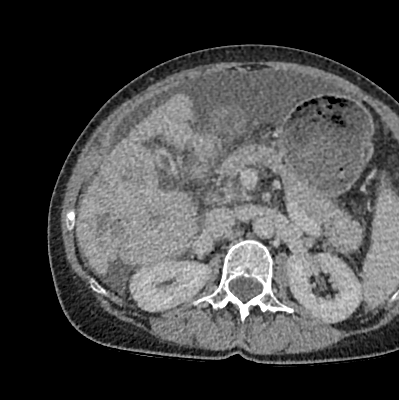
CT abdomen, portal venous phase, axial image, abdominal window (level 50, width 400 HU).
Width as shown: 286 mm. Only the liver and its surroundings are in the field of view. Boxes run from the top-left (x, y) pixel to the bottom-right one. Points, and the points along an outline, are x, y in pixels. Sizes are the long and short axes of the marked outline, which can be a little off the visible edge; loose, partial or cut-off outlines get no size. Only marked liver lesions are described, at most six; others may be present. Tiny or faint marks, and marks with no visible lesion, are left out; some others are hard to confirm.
- Findings: There is a hypoattenuating, poorly enhancing lesion in the right liver lobe.
- Appearance: It measures about 50 HU against about 90 HU in the liver around it.
- Position: (103, 222).
- Impression: Hypoattenuating, poorly enhancing lesion in the right liver lobe on this slice.